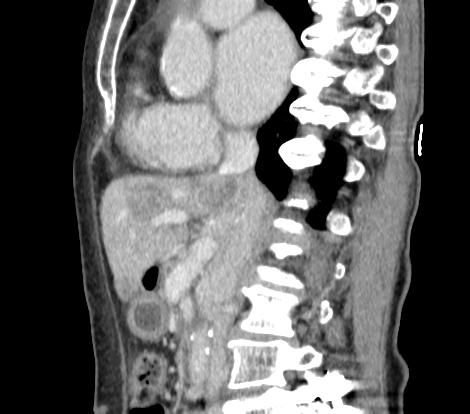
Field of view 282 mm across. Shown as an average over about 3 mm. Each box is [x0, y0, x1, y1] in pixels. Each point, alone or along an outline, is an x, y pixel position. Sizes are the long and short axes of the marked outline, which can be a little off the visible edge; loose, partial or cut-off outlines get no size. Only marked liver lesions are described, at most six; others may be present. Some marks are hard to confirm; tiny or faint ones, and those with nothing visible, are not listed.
CT of the upper abdomen, portal venous phase, sagittal reformatted image, abdominal window (level 50, width 350 HU).
This plane shows three marked liver lesions. (1) 2.8 x 2.4 cm rounded hypoattenuating lesion in the liver, outline 137,180 157,180 158,182 164,183 170,190 171,201 169,207 147,221 136,219 130,214 127,206 129,194 128,187. (2) Hypoattenuating lesion, in the liver, at (227, 191). (3) Hypoattenuating lesion in the left lobe, at (127, 285). Lesion 1 measures about 90 HU against about 115 HU in the liver around it.